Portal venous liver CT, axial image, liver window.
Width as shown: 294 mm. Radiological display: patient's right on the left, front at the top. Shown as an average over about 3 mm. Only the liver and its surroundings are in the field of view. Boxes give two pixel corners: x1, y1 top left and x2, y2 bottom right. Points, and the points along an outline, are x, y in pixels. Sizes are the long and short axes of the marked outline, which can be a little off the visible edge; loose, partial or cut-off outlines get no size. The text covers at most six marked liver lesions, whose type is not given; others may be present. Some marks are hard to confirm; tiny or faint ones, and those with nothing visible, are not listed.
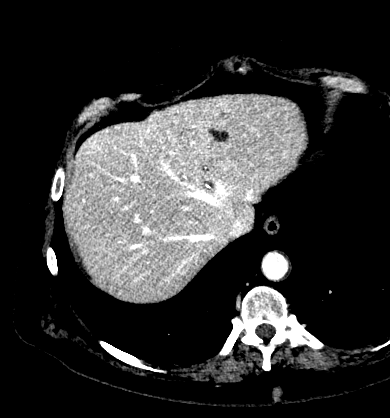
{"findings": "There is a hypoattenuating lesion in the left liver lobe, measuring about 13 by 7 mm.", "appearance": "Its attenuation is about 20 HU; the adjacent liver is about 115 HU. Its margin is well defined.", "position": "It lies within x1=211 y1=131 x2=227 y2=140.", "impression": "Hypoattenuating lesion, 1.3 cm, in the left liver lobe."}